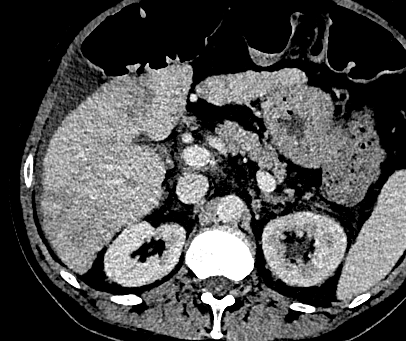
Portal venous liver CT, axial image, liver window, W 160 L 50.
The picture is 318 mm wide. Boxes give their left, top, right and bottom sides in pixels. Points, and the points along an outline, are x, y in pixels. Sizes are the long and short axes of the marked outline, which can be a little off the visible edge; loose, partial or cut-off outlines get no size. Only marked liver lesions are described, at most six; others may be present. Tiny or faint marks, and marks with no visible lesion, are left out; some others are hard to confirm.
Findings: This slice shows a hypoattenuating mass lesion in the liver. It is larger on the slices above. Its attenuation is about 55 HU; the adjacent liver is about 75 HU. Position: (135, 97).
Impression: Hypoattenuating mass lesion in the liver on this slice.